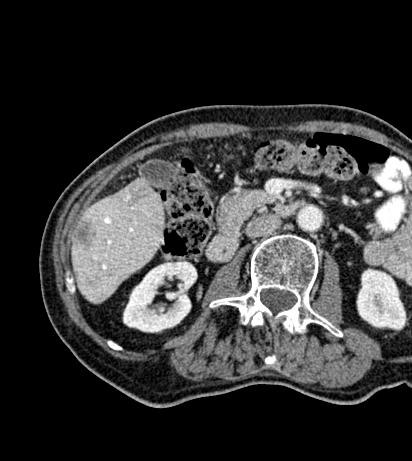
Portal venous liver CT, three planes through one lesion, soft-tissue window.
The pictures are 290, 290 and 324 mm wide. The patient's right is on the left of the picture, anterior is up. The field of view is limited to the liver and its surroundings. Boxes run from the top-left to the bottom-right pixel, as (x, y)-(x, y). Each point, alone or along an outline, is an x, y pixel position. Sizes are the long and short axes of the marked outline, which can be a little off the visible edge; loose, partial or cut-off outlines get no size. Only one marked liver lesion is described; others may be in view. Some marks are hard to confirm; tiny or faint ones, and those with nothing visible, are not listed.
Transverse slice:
Hypoattenuating lesion in the right hepatic lobe, about 18 by 15 mm. Its attenuation is about 65 HU; the adjacent liver is about 130 HU. Its edge follows (84, 221) (90, 222) (95, 231) (95, 235) (88, 245) (81, 244) (75, 238) (76, 228) (81, 222).
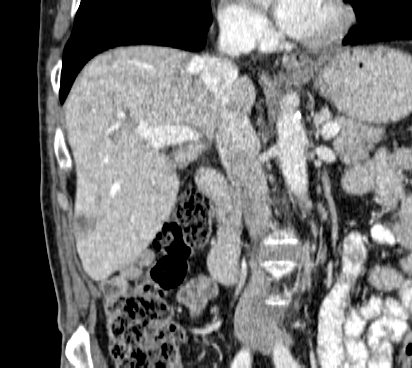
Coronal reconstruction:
16 by 15 mm. Its outline runs through (79, 215) (90, 215) (91, 218) (95, 218) (96, 221) (94, 229) (90, 231) (89, 234) (79, 234) (79, 232) (76, 231) (74, 225) (75, 220) (79, 217).
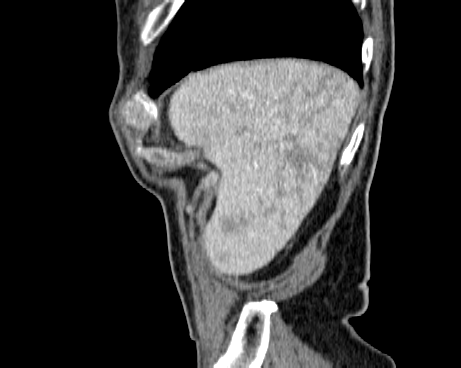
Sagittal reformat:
18 by 15 mm. Its outline runs through (227, 215) (241, 215) (241, 217) (245, 220) (245, 224) (239, 231) (236, 232) (236, 234) (228, 234) (227, 231) (223, 231) (222, 229) (222, 220) (223, 218) (226, 218).
IMPRESSION: The lesion is 1.6 x 1.8 x 1.5 cm in extent (transverse x anteroposterior x craniocaudal), about 2 mL.